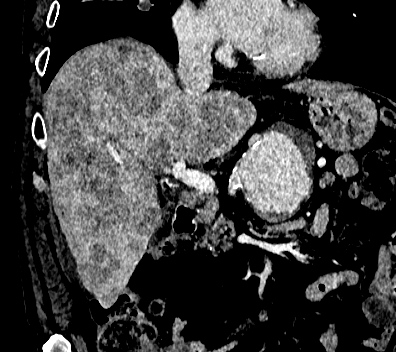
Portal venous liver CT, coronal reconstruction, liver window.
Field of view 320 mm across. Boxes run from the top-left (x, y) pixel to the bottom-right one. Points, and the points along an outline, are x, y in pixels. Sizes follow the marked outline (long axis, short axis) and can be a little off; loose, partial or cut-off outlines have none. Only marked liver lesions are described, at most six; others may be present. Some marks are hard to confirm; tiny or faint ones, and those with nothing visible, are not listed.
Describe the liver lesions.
There are at least seven marked areas on this plane; they are parts of at least two liver lesions. (1a) Large hypoattenuating part in the right liver lobe, at (105, 210). (1b) Lobulated hypoattenuating part, in the liver, at (217, 113). (1c) Lobulated hypoattenuating part, mainly in the right lobe, at (140, 93). (1d) Hypoattenuating part in the liver, at (159, 154). (1e) Hypoattenuating part in the liver, at (182, 121). (1f) Hypoattenuating part, in the right lobe, at (134, 245).
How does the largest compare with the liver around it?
Part 1a is hypoattenuating to the liver parenchyma by about 20 HU (70 versus 90 HU). It could be a cluster of lesions or two adjacent lesions that have merged.